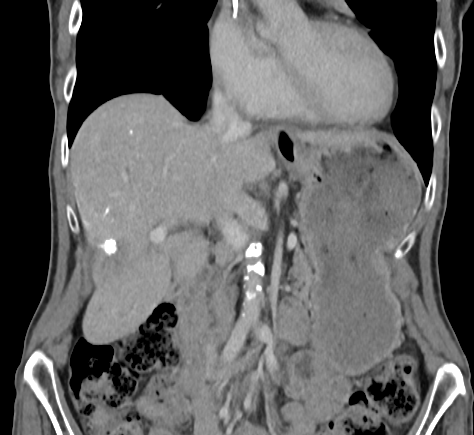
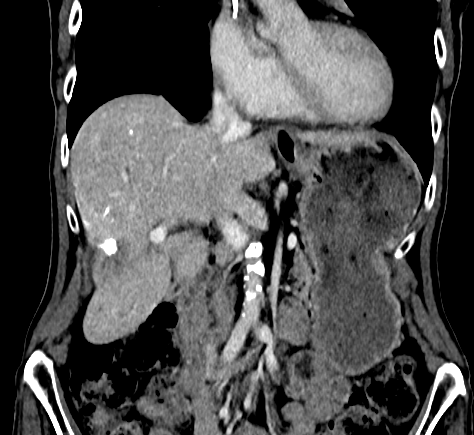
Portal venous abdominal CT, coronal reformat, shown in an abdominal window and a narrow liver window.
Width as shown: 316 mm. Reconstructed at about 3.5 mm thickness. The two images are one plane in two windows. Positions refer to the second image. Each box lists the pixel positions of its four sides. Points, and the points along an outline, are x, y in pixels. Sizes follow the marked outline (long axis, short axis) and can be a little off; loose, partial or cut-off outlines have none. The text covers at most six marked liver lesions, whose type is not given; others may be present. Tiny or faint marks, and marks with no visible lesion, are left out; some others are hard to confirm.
- Findings: Heterogeneous lesion in the right hepatic lobe.
- Appearance: A markedly hyperattenuating focus of over 500 HU lies within it at (109, 246).
- Position: (119, 258).
- Impression: Heterogeneous lesion in the right hepatic lobe.